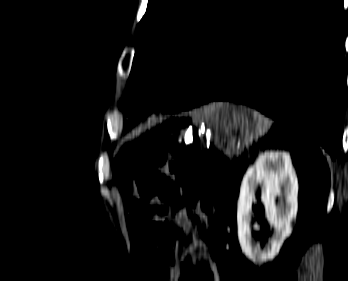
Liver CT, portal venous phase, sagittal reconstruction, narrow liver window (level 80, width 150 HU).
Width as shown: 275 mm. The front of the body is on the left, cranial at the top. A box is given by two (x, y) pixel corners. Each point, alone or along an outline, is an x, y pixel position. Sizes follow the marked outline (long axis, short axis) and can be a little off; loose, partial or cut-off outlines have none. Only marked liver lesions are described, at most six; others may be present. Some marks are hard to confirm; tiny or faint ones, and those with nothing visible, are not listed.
This plane shows a large lobulated lesion in the liver. Its outline is notched, as when neighboring lesions touch. A markedly hyperattenuating focus of over 300 HU lies within it at (202, 128). It lies at (223, 121).